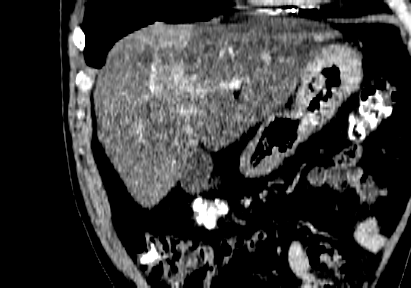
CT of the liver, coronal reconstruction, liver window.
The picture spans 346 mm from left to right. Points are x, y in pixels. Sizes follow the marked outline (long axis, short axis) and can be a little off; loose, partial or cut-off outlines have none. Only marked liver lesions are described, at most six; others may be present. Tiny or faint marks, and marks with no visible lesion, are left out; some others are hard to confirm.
Description: Lesion in the left hepatic lobe. Position: (203, 56).
Impression: Lesion in the left hepatic lobe.